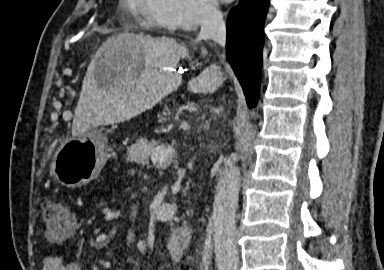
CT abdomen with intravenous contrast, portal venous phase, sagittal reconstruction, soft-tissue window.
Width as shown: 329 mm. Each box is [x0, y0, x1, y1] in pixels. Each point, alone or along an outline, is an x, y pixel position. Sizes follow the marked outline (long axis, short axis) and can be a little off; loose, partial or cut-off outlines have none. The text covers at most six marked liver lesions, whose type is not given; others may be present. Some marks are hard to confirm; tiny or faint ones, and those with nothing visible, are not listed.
A hypoattenuating, poorly enhancing mass is seen in the left liver lobe; it measures about 5.4 x 4.3 cm on this plane. Its attenuation is about 50 HU; the adjacent liver is about 85 HU. Location on the image: [93, 35, 144, 94].